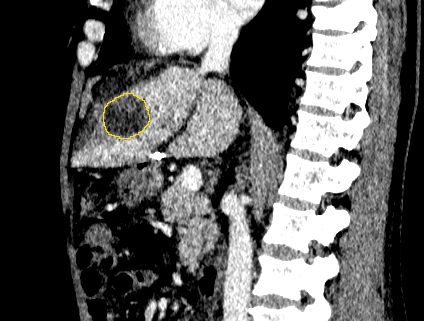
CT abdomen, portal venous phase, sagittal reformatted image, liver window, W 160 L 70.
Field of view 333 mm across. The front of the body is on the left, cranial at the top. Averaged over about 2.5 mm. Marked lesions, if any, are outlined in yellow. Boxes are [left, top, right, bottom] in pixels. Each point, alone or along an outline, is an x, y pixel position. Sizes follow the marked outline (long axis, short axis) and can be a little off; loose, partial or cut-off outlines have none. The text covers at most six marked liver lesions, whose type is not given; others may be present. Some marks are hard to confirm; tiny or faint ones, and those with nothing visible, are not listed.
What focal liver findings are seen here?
A hypoattenuating mass lesion is seen in the left hepatic lobe; it measures about 3.7 x 3.2 cm on this plane.
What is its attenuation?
It is hypoattenuating to the liver parenchyma by about 70 HU (30 versus 100 HU).